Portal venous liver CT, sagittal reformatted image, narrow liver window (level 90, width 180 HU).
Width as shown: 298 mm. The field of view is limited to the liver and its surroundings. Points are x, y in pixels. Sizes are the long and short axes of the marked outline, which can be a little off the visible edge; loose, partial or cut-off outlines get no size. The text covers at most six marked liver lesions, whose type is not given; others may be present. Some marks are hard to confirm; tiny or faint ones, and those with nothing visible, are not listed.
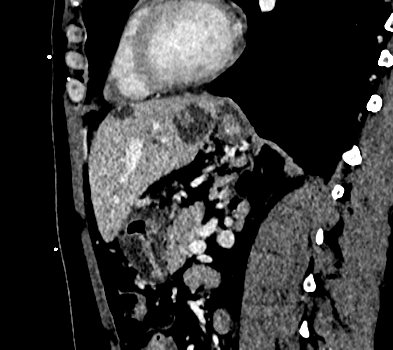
On this image: This plane shows two marked liver lesions. (1) 33 by 30 mm round hypoattenuating mass lesion in the left hepatic lobe, at (193, 122). (2) 16 by 10 mm ovoid poorly enhancing, hypoattenuating lesion in the left hepatic lobe, at (123, 112). Lesion 1 measures about 45 HU against about 95 HU in the liver around it. It enhances only in part, measuring from about 25 to 85 HU.
Impression: Multiple liver lesions in the left lobe, up to 3.3 cm here.